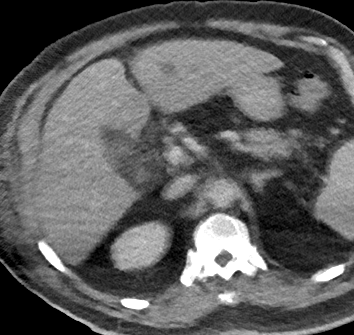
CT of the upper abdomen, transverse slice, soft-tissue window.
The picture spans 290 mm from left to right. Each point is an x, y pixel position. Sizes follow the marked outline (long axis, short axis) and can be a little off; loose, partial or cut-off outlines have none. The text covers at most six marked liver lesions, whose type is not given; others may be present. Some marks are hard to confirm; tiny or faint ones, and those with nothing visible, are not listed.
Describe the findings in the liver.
This slice shows a hypoattenuating focal lesion in the liver, about 1.3 x 1.1 cm.
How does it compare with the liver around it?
Its attenuation is about 25 HU; the adjacent liver is about 75 HU.
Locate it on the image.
Position: (168, 68).